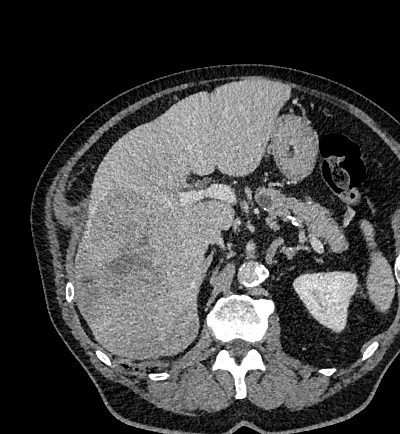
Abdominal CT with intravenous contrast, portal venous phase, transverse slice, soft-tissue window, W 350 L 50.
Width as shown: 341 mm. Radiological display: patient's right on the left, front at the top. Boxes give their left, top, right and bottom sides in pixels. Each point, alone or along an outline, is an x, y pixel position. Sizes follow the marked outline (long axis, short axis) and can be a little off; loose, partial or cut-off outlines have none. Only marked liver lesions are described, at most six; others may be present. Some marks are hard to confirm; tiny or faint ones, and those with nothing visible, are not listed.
There is a large hypoattenuating mass lesion mostly in the right hepatic lobe, subcapsular. It is hypoattenuating to the liver parenchyma by about 20 HU (75 versus 95 HU). Position: (137, 304).